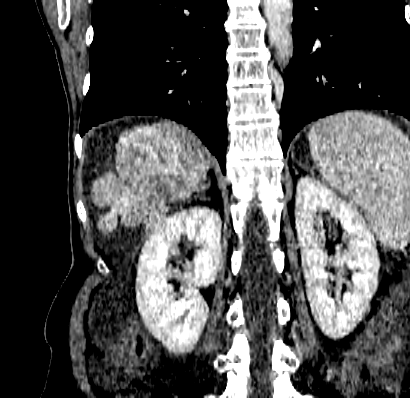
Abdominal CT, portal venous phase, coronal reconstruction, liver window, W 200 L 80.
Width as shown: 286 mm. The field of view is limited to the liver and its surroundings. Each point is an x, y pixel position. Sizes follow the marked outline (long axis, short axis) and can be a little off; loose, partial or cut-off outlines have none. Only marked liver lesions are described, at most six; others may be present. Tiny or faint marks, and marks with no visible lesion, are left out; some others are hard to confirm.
{"findings": "This plane shows a hypoattenuating lesion in the right liver lobe.", "appearance": "It measures about 65 HU against about 100 HU in the liver around it.", "position": "(161, 190).", "impression": "Hypoattenuating lesion in the right liver lobe on this plane."}